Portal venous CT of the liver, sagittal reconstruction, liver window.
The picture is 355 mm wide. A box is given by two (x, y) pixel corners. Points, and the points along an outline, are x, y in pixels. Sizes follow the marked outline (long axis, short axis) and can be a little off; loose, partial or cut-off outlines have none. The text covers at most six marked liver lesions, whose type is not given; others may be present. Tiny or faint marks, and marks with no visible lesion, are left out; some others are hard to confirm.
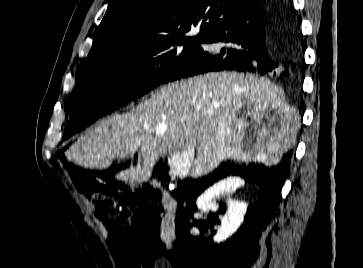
There is a large lobulated hypoattenuating mass lesion in the right liver lobe. It is hypoattenuating to the liver parenchyma by about 20 HU (80 versus 100 HU). It could be a cluster of lesions or two adjacent lesions that have merged. Location on the image: (257, 129).